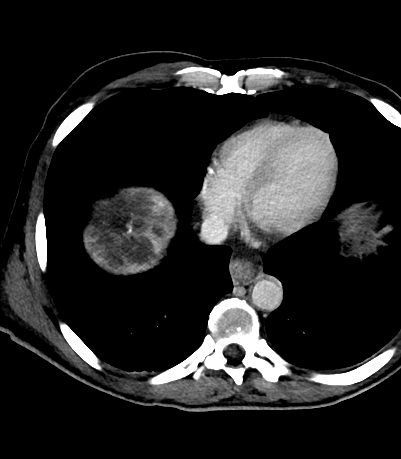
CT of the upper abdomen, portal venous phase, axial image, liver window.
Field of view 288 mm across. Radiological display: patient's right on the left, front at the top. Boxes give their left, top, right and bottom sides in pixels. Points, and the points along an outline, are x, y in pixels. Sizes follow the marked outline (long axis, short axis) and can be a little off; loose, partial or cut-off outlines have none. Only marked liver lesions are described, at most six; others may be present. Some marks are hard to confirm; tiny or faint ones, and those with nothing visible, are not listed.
Findings: A large lesion is seen mainly in the right lobe, subcapsular. This slice passes near its upper end. It is partially enhancing, ranging from about 15 to 80 HU. Location on the image: (120, 231).
Conclusion: Large lesion mainly in the right lobe on this slice.